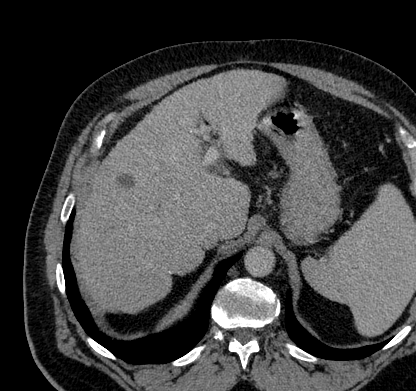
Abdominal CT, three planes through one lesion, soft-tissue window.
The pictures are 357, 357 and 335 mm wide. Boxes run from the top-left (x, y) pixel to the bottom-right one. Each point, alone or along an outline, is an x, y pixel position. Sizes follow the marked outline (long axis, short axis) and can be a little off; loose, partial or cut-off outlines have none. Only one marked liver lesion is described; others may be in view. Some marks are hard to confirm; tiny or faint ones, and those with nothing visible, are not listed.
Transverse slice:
This slice shows a hypoattenuating lesion in the right hepatic lobe, about 1.7 x 1.3 cm. It is hypoattenuating to the liver parenchyma by about 55 HU (15 versus 70 HU). Position: (116, 173) to (134, 188).
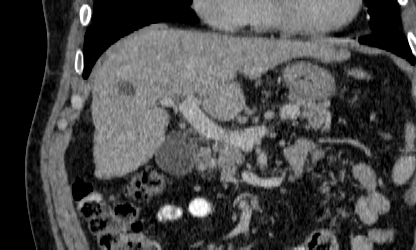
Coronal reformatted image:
1.8 x 1.4 cm. It lies within (116, 79) to (134, 95).
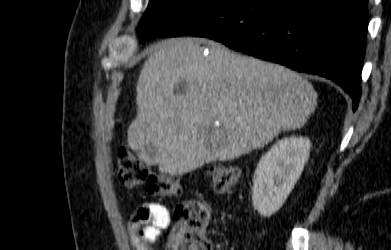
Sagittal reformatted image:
1.7 x 1.2 cm. Its bounding box is (173, 79) to (188, 95).
IMPRESSION: The lesion spans 16 mm transverse, 14 mm anteroposterior and 14 mm craniocaudal, volume about 1.7 mL.